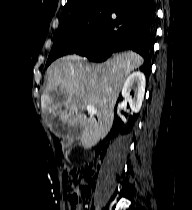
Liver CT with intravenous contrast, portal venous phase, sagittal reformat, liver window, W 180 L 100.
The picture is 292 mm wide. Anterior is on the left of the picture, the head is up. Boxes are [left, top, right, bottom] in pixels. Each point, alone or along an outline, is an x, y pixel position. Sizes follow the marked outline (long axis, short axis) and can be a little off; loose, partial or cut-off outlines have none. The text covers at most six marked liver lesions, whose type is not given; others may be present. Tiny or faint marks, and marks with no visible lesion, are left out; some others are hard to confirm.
- Findings: This plane shows two marked areas that join into one lesion outside it. (1a) Large hypoattenuating part in the liver, at (67, 133). (1b) Hypoattenuating part, in the liver, at (57, 97).
- Appearance: Part 1a is hypoattenuating to the liver parenchyma by about 35 HU (70 versus 105 HU). Its outline is notched, as when neighboring lesions touch.